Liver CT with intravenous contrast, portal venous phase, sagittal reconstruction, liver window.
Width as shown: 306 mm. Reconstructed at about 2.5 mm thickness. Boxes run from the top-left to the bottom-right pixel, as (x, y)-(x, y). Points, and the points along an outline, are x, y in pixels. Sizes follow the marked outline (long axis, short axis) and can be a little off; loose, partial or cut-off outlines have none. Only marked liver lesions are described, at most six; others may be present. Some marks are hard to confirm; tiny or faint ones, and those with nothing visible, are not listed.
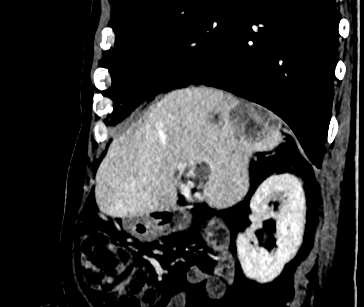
This plane shows two marked areas that join into one lesion outside it. (1a) 41 x 32 mm poorly enhancing, hypoattenuating part in the right liver lobe, toward the back, subcapsular, outline (241, 101) (245, 101) (248, 102) (249, 104) (264, 108) (276, 119) (276, 124) (269, 133) (269, 135) (263, 140) (259, 142) (250, 142) (245, 140) (242, 137) (238, 138) (235, 137) (234, 126) (229, 118) (229, 112) (233, 107). (1b) 11 x 9 mm hypoattenuating, poorly enhancing part in the right lobe, outline (212, 112) (219, 115) (220, 120) (218, 123) (212, 122) (210, 120) (210, 113). Part 1a is hypoattenuating to the liver parenchyma by about 35 HU (55 versus 90 HU).